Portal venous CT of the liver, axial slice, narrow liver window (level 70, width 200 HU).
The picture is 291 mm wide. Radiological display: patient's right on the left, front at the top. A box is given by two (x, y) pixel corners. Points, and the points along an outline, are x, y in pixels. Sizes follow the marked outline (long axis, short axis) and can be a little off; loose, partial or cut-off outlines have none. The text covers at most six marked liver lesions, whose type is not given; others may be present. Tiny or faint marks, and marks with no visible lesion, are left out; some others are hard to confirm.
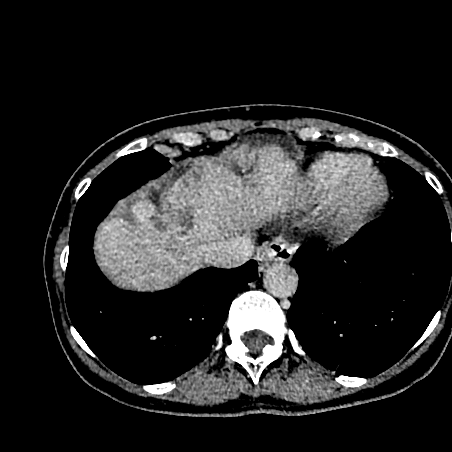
One marked liver lesion appears as at least two separate parts on this slice. (1a) Hypoattenuating part, in the liver, at (166, 217). This slice passes near its upper end. (1b) Hypoattenuating part, in the liver, at (186, 173). This slice passes near its upper end. Part 1a's attenuation is about 70 HU; the adjacent liver is about 95 HU.